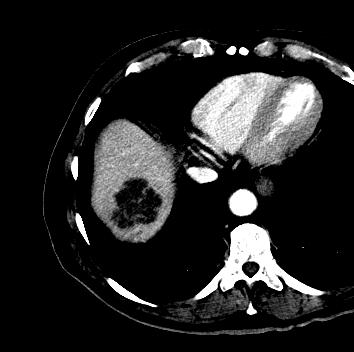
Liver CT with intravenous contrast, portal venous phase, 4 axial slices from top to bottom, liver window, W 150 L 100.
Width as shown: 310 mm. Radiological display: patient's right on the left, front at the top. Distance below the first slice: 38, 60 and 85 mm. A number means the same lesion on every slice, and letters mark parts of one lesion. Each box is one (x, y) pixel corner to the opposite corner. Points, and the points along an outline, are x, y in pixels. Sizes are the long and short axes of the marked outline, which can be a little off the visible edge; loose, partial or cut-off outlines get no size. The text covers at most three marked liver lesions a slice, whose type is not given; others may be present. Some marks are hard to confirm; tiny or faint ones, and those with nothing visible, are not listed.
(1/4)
(1) Hypoattenuating lesion in the right lobe, about 4.8 x 4.2 cm. It measures about 30 HU against about 110 HU in the liver around it. Its margin is well defined. Position: (111, 178) to (161, 228).
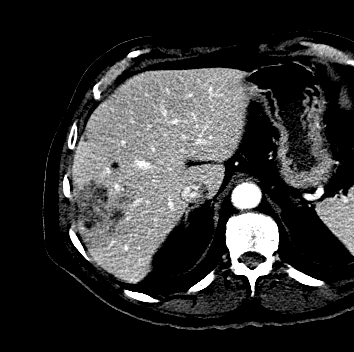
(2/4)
This slice shows at least three marked liver lesions. (2) Hypoattenuating mass, in the right lobe, at (91, 207). (3) 0.7 cm hypoattenuating focal lesion in the right lobe, within (111, 162) to (118, 168). (4) 0.3 cm hypoattenuating focal lesion in the right hepatic lobe, within (84, 138) to (87, 140). Lesions 3 and 4 are too small to characterize. Lesion 2 is hypoattenuating to the liver parenchyma by about 35 HU (75 versus 110 HU).
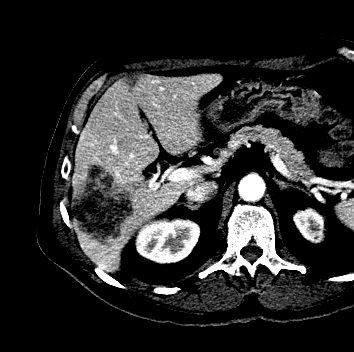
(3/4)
(2) Hypoattenuating lesion in the right hepatic lobe, about 6.8 x 5.4 cm. Its attenuation is about 45 HU; the adjacent liver is about 120 HU. It enhances only in part, measuring from about 20 to 85 HU. It lies within (71, 165) to (132, 241).
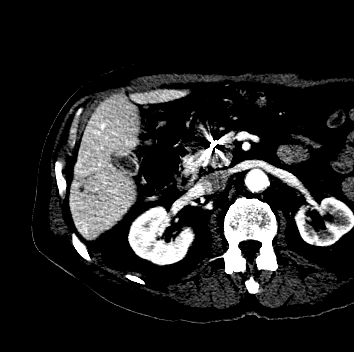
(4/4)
(2) This slice shows a hypoattenuating focal lesion in the right lobe. This slice passes near its lower end. Location on the image: (81, 188).
Impression: Four liver lesions are marked in the scan in the right lobe.